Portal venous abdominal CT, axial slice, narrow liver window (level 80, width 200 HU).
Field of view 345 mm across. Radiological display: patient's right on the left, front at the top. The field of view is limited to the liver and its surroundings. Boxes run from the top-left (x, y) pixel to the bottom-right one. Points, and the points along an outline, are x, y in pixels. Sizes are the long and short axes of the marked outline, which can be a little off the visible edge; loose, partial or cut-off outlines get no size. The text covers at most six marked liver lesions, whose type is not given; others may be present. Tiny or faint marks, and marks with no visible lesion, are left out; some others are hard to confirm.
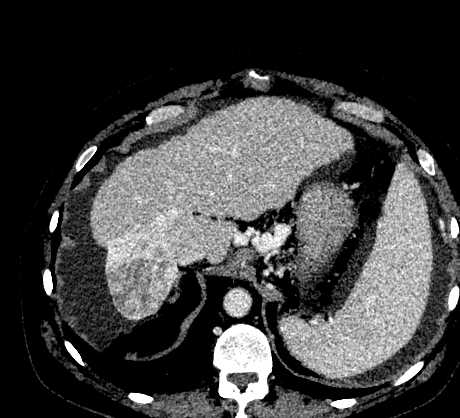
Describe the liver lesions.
This slice shows a hypoattenuating mass in the right lobe, posteriorly, about 5.6 x 4.6 cm.
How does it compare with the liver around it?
Its attenuation is about 95 HU; the adjacent liver is about 125 HU.
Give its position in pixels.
Location on the image: (108, 247) to (168, 318).